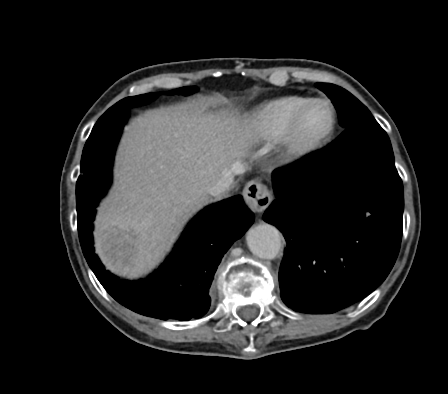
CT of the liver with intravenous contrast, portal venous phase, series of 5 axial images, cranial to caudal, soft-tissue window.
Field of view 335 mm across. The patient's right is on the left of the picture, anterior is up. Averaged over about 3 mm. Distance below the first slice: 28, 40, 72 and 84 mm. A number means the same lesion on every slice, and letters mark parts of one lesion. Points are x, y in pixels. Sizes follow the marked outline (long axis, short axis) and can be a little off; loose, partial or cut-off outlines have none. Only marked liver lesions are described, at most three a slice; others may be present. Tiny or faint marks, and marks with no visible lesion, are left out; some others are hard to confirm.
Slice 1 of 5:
(1) There is a mildly hypoattenuating mass in the right liver lobe, toward the back. This slice passes near its upper end. Its attenuation is about 70 HU; the adjacent liver is about 85 HU. It lies at (120, 248).
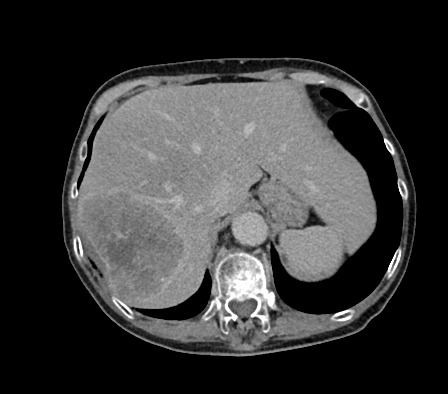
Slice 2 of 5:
(1) There is a hypoattenuating, poorly enhancing mass lesion in the right hepatic lobe, measuring about 87 x 62 mm. It is hypoattenuating to the liver parenchyma by about 30 HU (55 versus 85 HU).
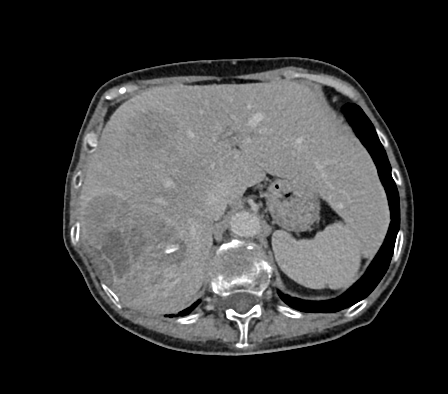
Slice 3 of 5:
Two marked liver lesions are seen on this slice. (1) 84 x 57 mm hypoattenuating lesion in the right hepatic lobe, at (140, 246). (2) Mildly hypoattenuating mass lesion, in the liver, at (155, 135). This slice passes near its upper end. Lesion 1's attenuation is about 60 HU; the adjacent liver is about 80 HU. It is partially enhancing, ranging from about 30 to 85 HU.
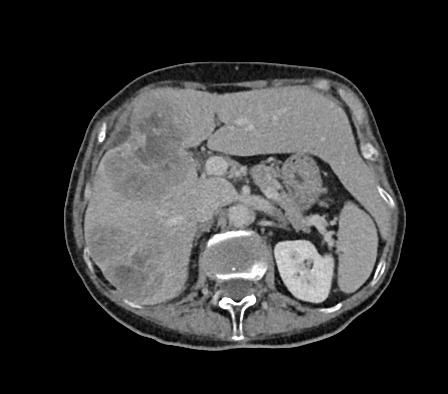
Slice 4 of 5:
This slice shows two marked liver lesions. (2) Hypoattenuating mass, 81 x 57 mm, in the liver, at (156, 163). (1) Lobulated hypoattenuating mass lesion in the right lobe, 70 x 41 mm overall, at (140, 273). Lesion 2 is hypoattenuating to the liver parenchyma by about 25 HU (65 versus 90 HU).
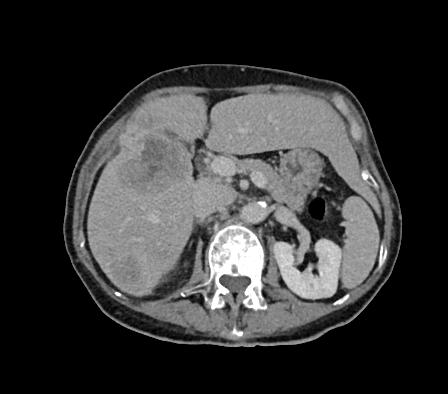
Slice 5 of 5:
There are at least three marked areas on this slice; they are parts of at least two liver lesions. (2a) Hypoattenuating part, 54 x 44 mm, mostly in the right hepatic lobe, at (162, 162). (1) Ovoid hypoattenuating mass lesion, in the right liver lobe, posteriorly, at (129, 272). This slice passes near its lower end. (2b) Faintly hypoattenuating part in the liver, at (148, 122). Part 2a measures about 65 HU against about 90 HU in the liver around it.
Conclusion: Marked liver lesions, with areas that join one another between slices.